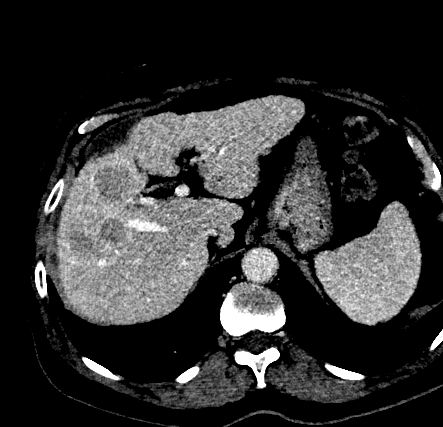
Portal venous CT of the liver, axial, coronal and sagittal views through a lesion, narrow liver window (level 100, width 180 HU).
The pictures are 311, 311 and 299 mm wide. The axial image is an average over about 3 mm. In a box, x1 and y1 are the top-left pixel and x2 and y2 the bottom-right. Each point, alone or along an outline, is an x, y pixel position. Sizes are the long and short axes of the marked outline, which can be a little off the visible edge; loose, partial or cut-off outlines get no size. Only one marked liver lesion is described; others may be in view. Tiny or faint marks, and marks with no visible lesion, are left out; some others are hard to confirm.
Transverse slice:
Rounded hypoattenuating focal lesion in the right hepatic lobe, about 1.7 x 1.6 cm. It is hypoattenuating to the liver parenchyma by about 25 HU (95 versus 120 HU). It lies within x1=100 y1=219 x2=123 y2=241.
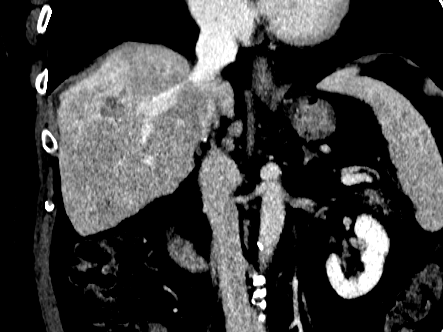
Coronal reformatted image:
1.7 x 1.6 cm. Position: x1=100 y1=97 x2=123 y2=116.
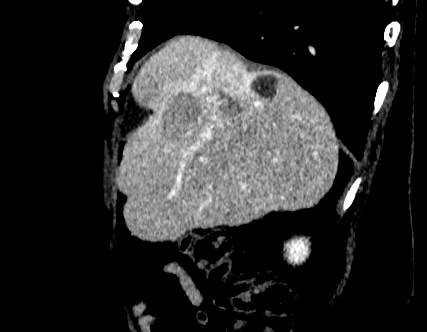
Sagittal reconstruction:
1.6 x 1.4 cm. Position: x1=219 y1=97 x2=241 y2=116.
Summary: The lesion is 1.7 x 1.6 x 1.5 cm in extent (transverse x anteroposterior x craniocaudal), about 1.9 mL.